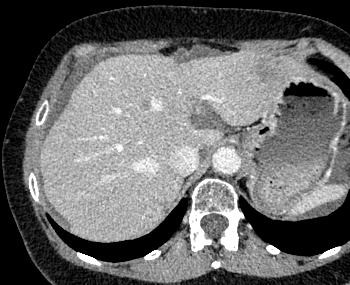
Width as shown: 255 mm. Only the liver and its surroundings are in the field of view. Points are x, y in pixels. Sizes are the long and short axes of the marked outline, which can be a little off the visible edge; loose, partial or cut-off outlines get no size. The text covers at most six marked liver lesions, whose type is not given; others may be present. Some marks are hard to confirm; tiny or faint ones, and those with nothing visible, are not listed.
Portal venous abdominal CT, axial slice, soft-tissue window.
- Findings: A round hypoattenuating lesion is seen in the left lobe; it measures about 22 x 19 mm on this slice.
- Appearance: Its attenuation is about 80 HU; the adjacent liver is about 105 HU.
- Impression: Round hypoattenuating lesion, 2.2 cm, in the left lobe.